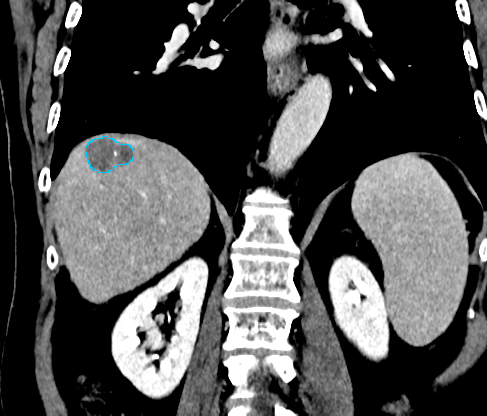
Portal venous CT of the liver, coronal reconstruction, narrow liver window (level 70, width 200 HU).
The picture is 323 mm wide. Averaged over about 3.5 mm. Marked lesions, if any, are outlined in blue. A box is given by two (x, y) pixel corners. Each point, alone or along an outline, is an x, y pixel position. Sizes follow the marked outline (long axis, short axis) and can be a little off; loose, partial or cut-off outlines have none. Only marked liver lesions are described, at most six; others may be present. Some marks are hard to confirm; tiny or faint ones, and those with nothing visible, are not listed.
There is a poorly enhancing, hypoattenuating mass in the right lobe, measuring about 31 by 24 mm. It measures about 60 HU against about 100 HU in the liver around it.